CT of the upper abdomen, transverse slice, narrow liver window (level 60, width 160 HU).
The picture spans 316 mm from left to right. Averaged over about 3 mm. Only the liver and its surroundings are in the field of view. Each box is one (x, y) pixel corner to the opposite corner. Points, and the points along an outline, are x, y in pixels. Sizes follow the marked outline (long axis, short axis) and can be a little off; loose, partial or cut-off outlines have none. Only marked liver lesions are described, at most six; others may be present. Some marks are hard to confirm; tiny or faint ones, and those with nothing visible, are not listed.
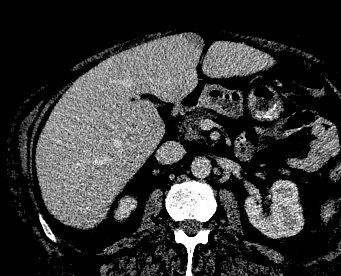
- Findings: This slice shows a hypoattenuating focal lesion in the left liver lobe, abutting the liver capsule.
- Appearance: Its attenuation is about 45 HU; the adjacent liver is about 65 HU.
- Position: (191, 37).
- Impression: Hypoattenuating focal lesion in the left liver lobe.